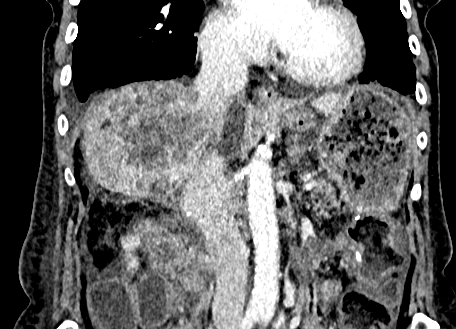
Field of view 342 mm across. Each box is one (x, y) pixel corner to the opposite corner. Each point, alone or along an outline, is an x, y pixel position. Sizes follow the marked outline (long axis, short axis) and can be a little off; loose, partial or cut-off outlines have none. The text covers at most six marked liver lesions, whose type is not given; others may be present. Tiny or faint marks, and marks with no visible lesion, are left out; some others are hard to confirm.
CT abdomen, coronal reformat, liver window.
Findings: Large faintly hypoattenuating mass lesion mostly in the right hepatic lobe. It measures about 45 HU against about 60 HU in the liver around it. Location on the image: (162, 128).
IMPRESSION: Large faintly hypoattenuating mass lesion mostly in the right hepatic lobe.